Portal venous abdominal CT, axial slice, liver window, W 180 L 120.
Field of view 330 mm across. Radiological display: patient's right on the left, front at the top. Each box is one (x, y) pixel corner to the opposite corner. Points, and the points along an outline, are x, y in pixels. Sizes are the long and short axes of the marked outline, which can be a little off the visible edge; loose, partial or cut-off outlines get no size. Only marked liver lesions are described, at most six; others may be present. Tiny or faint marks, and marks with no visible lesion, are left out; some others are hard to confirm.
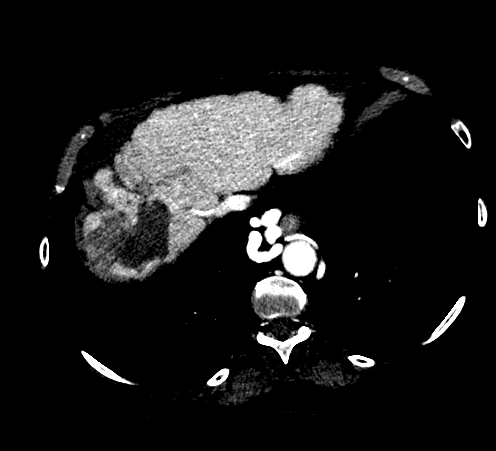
- Findings: There is a hypoattenuating mass lesion in the right lobe, measuring about 6.3 x 4.0 cm.
- Appearance: It is hypoattenuating to the liver parenchyma by about 85 HU (60 versus 145 HU). It enhances only in part, measuring from about 35 to 110 HU.
- Position: Its outline runs through 154,200 163,203 169,214 167,253 163,257 152,259 140,267 128,267 113,261 97,259 82,248 79,242 80,232 92,227 102,216 107,213 117,212 122,213 129,219 132,219 141,204.
- Impression: Hypoattenuating mass lesion, 6.3 cm, in the right lobe.